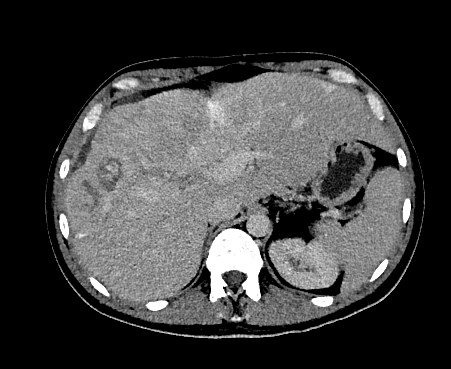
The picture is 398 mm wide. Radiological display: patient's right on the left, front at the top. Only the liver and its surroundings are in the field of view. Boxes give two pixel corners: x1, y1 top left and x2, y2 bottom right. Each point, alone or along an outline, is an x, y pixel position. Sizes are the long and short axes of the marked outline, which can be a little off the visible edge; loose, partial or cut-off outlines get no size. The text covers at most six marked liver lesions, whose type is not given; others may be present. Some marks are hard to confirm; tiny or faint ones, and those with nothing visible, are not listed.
CT of the upper abdomen, axial image, narrow liver window (level 70, width 180 HU).
Description: At least two marked liver lesions are seen on this slice. (1) Large heterogeneous lesion, in the right liver lobe, at (102, 178). It is larger on the slices above. (2) Mildly hypoattenuating lesion in the left liver lobe, at (241, 113). This slice passes near its lower end.
Summary: Multiple liver lesions in both lobes.